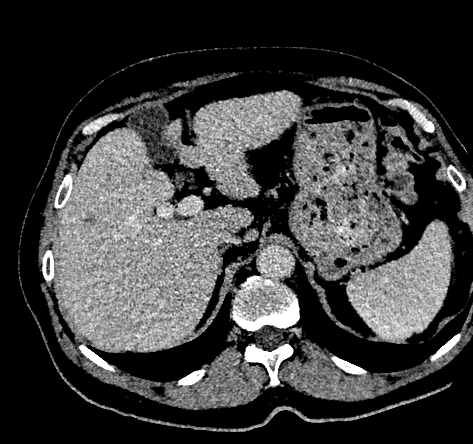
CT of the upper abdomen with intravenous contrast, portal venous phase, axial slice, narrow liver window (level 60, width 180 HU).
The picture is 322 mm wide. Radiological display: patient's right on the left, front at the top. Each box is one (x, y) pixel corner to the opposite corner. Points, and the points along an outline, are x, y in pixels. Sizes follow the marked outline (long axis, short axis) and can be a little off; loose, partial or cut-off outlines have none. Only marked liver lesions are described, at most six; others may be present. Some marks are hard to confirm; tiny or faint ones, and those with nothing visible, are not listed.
On this image: This slice shows a hypoattenuating lesion in the right liver lobe, about 7 by 5 mm. It is too small to characterize. Location on the image: (85, 217) to (94, 223).
IMPRESSION: Hypoattenuating lesion in the right liver lobe, up to 7 mm here.